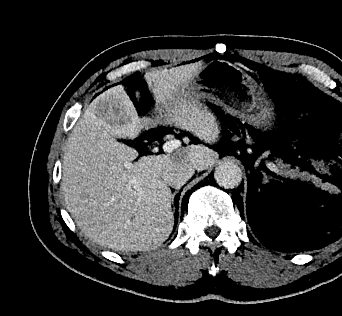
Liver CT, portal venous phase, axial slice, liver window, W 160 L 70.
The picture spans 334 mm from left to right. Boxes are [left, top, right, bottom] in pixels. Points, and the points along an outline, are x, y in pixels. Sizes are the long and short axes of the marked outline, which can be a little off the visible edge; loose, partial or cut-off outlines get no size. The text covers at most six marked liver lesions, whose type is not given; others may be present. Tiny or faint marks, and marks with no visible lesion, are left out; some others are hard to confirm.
FINDINGS: This slice shows a hypoattenuating mass lesion in the right hepatic lobe, about 3.8 x 3.0 cm. It is hypoattenuating to the liver parenchyma by about 20 HU (75 versus 95 HU). Position: [93, 97, 129, 129].
IMPRESSION: Hypoattenuating mass lesion in the right hepatic lobe, up to 3.8 cm here.